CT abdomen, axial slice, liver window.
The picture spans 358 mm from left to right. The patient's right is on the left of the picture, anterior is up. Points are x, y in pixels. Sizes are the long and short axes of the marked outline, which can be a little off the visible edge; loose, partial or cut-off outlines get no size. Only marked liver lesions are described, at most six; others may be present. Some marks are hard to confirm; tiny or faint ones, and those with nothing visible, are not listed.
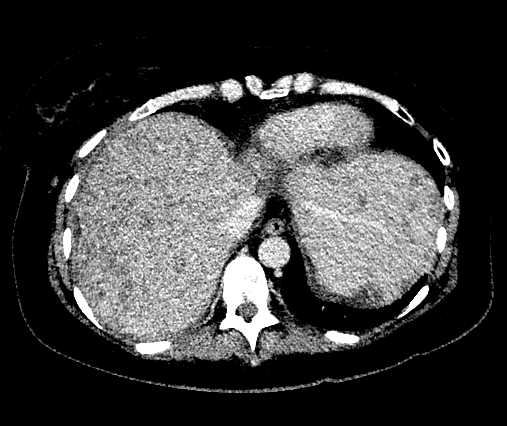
Two focal liver lesions are marked on this slice. (1) Hypoattenuating focal lesion, 8 mm, in the left liver lobe, at (415, 179). (2) Hypoattenuating focal lesion, 6 by 4 mm, in the right liver lobe, toward the back, at (100, 294). Both are too small to characterize.